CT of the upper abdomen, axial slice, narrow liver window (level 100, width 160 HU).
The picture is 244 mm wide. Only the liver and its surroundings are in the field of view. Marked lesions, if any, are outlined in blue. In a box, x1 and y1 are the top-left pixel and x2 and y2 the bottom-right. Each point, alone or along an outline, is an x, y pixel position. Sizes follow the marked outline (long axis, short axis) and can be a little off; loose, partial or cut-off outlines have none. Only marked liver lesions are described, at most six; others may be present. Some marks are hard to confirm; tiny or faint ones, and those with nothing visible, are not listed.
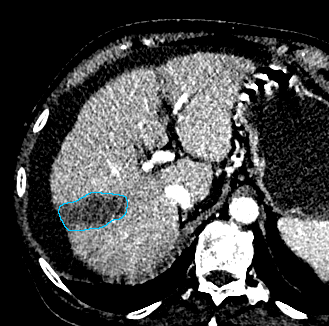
On this image: Hypoattenuating mass lesion in the right lobe, about 5.1 x 2.6 cm. It measures about 65 HU against about 120 HU in the liver around it.
IMPRESSION: Hypoattenuating mass lesion in the right lobe, 5.1 cm on this slice.